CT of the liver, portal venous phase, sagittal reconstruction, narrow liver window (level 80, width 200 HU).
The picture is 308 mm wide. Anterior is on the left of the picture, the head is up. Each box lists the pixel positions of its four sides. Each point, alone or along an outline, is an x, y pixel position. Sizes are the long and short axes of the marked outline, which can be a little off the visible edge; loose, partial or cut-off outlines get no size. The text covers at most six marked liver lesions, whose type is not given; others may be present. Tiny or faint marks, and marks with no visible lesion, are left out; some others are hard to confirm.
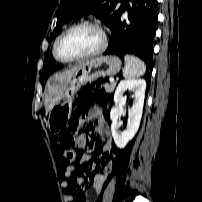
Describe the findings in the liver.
There is a round hypoattenuating lesion in the left hepatic lobe, measuring about 1.6 x 1.5 cm.
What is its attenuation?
It is hypoattenuating to the liver parenchyma by about 20 HU (65 versus 85 HU).
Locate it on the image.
Its edge follows (53, 76) (56, 77) (56, 78) (59, 81) (58, 84) (56, 84) (55, 86) (54, 86) (53, 84) (51, 84) (50, 83) (50, 79) (51, 77).